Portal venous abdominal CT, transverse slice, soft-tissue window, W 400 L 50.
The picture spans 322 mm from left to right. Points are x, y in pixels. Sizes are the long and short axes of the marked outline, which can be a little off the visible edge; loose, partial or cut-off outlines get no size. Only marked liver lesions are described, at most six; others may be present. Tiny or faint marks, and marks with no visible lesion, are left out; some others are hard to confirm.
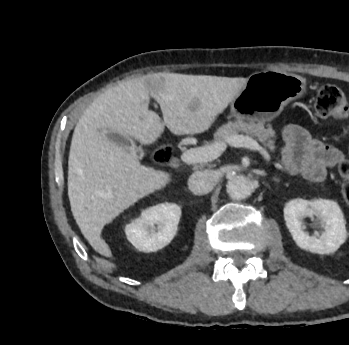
- Findings: Two focal liver lesions are marked on this slice. (1) Hypoattenuating lesion, in the liver, at (155, 85). It is larger on the slices above. (2) Hypoattenuating lesion, 13 x 11 mm, in the left hepatic lobe, at (195, 104).
- Appearance: Lesion 1's attenuation is about 75 HU; the adjacent liver is about 105 HU.
- Impression: Multiple liver lesions.